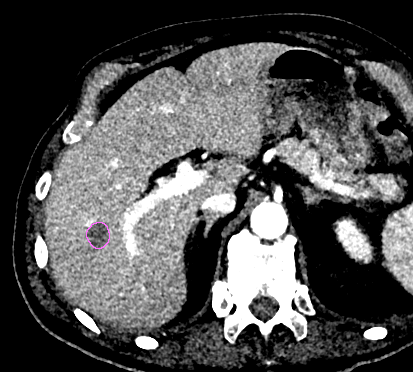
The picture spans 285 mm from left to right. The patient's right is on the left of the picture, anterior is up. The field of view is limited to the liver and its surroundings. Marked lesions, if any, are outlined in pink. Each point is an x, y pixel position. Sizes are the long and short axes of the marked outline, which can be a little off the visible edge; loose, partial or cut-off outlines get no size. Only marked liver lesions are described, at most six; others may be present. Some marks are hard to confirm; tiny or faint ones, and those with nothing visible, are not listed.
CT of the liver, axial image, liver window.
- Findings: This slice shows a hypoattenuating focal lesion in the right lobe, about 17 by 15 mm.
- Appearance: It is hypoattenuating to the liver parenchyma by about 60 HU (60 versus 120 HU).
- Impression: Hypoattenuating focal lesion in the right lobe, up to 1.7 cm here.